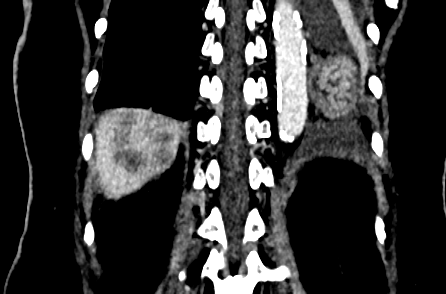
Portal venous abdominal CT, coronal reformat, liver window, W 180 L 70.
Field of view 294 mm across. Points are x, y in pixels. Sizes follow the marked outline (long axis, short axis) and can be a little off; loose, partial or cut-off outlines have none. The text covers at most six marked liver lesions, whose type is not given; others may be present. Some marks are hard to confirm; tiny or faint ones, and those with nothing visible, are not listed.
Findings: Hypoattenuating lesion in the right lobe. It is hypoattenuating to the liver parenchyma by about 35 HU (65 versus 100 HU). It is partially enhancing, ranging from about 35 to 85 HU. It could be a cluster of lesions or two adjacent lesions that have merged. Location on the image: (133, 161).
Summary: Hypoattenuating lesion in the right lobe on this plane.